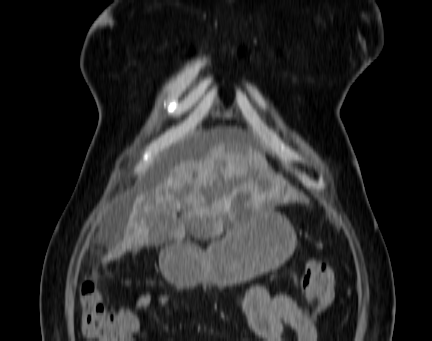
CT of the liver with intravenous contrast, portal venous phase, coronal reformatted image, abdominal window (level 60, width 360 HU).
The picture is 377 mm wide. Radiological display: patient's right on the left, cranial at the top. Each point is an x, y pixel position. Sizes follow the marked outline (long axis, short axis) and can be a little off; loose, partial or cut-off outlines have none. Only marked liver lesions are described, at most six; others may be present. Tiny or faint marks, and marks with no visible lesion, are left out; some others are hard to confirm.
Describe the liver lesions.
Large lesion mainly in the left lobe.
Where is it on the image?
Position: (249, 189).